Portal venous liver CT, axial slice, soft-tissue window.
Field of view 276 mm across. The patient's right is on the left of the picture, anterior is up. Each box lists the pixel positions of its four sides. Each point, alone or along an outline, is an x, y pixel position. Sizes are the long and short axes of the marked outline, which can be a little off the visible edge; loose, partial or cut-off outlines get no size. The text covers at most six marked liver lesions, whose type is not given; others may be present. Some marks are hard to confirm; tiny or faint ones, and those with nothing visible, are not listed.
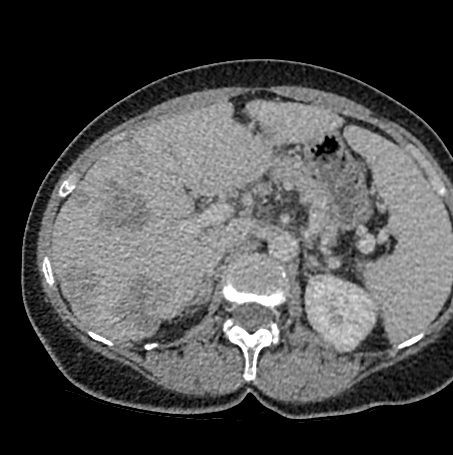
Findings: One marked liver lesion appears as at least three separate parts on this slice. (1a) Round hypoattenuating part, 36 x 33 mm, in the right hepatic lobe, outline (139, 275) (143, 275) (161, 284) (168, 290) (166, 301) (158, 308) (157, 321) (149, 330) (143, 330) (120, 320) (113, 310) (119, 293) (130, 280). (1b) Rounded poorly enhancing, hypoattenuating part, 36 x 31 mm, in the right lobe, outline (110, 179) (124, 182) (131, 193) (140, 196) (144, 200) (149, 212) (149, 219) (141, 229) (136, 231) (106, 229) (100, 224) (99, 216) (104, 207) (101, 191). (1c) 28 x 23 mm hypoattenuating part in the right liver lobe, outline (73, 267) (91, 270) (100, 278) (103, 284) (102, 293) (86, 310) (81, 309) (74, 304) (66, 293) (65, 276). Part 1a's attenuation is about 60 HU; the adjacent liver is about 95 HU. It enhances only in part, measuring from about 30 to 90 HU.